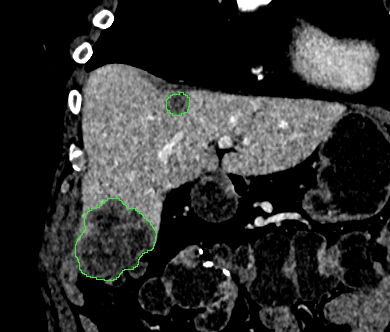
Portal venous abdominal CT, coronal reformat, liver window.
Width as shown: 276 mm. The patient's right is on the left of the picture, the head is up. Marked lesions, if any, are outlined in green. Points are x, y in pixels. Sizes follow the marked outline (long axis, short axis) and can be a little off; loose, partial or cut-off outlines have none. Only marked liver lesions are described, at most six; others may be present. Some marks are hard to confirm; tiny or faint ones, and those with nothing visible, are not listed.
Findings: Two focal liver lesions are marked on this plane. (1) Poorly enhancing, hypoattenuating lesion, 59 by 49 mm, mostly in the right hepatic lobe, abutting the liver capsule, at (115, 237). (2) 17 by 14 mm rounded hypoattenuating lesion in the liver, at (177, 104). Lesion 1 measures about 50 HU against about 105 HU in the liver around it.
IMPRESSION: Two liver lesions, the largest 5.9 cm on this plane.